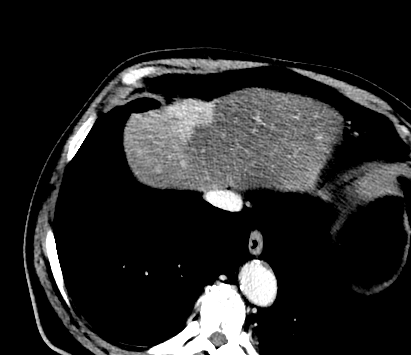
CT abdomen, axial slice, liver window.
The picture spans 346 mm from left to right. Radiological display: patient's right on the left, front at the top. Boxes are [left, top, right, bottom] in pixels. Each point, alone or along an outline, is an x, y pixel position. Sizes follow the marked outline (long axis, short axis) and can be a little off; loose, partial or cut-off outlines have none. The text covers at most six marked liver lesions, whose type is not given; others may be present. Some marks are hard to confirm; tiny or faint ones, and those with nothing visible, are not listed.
There is a lesion in the left hepatic lobe. Position: (205, 138).